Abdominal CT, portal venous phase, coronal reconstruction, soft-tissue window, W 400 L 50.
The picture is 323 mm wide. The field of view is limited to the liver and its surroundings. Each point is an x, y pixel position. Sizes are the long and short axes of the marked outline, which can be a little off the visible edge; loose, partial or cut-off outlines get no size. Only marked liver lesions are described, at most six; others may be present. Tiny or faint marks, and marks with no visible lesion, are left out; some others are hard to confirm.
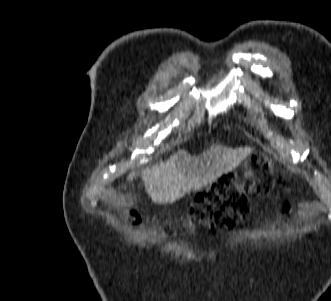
Description: This plane shows a hypoattenuating mass lesion in the left hepatic lobe. It is hypoattenuating to the liver parenchyma by about 45 HU (30 versus 75 HU). It is heterogeneous, ranging from about -95 to 50 HU. Position: (201, 160).
Summary: Hypoattenuating mass lesion in the left hepatic lobe on this plane.